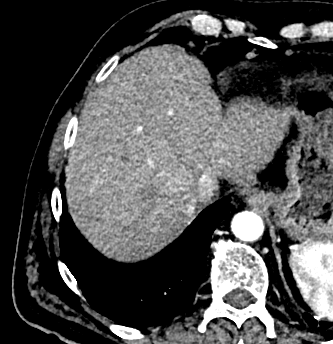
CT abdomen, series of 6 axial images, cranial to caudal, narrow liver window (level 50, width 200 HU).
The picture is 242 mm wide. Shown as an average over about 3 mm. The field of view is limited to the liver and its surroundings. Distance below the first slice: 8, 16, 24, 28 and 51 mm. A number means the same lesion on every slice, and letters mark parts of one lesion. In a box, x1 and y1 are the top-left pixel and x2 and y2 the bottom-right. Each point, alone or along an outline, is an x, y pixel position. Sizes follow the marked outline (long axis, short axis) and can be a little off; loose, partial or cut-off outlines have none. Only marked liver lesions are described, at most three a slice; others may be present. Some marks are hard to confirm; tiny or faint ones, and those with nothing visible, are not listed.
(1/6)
(1) There is a round hypoattenuating lesion in the right hepatic lobe. It is larger on the slices below. It measures about 50 HU against about 70 HU in the liver around it. Position: (150, 194).
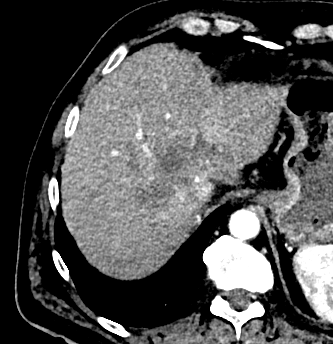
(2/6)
(1) This slice shows a large hypoattenuating mass lesion in the liver. It measures about 45 HU against about 75 HU in the liver around it. Its outline is notched, as when neighboring lesions touch. It lies at (174, 158).
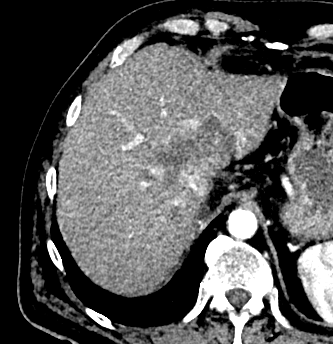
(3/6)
This slice shows two marked areas that join into one lesion outside it. (1a) Large hypoattenuating part in the liver, at (210, 141). (1b) 10 x 8 mm hypoattenuating part in the right hepatic lobe, within x1=170 y1=207 x2=180 y2=219. Part 1a's attenuation is about 50 HU; the adjacent liver is about 70 HU. It may consist of adjoining lesions.
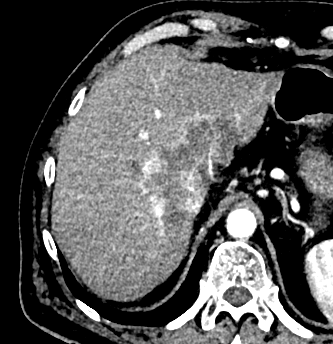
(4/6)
Two marked liver lesions are seen on this slice. (1) Large hypoattenuating lesion in the liver, at (205, 142). (2) 7 x 5 mm hypoattenuating focal lesion in the right hepatic lobe, within x1=130 y1=162 x2=138 y2=171. Lesion 1 measures about 50 HU against about 75 HU in the liver around it. It may consist of adjoining lesions.
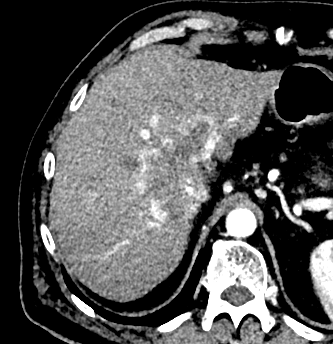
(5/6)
This slice shows three marked areas, which belong to two liver lesions. (1a) Large hypoattenuating part, in the liver, at (174, 163). (1b) Mildly hypoattenuating part, in the left hepatic lobe, abutting the liver capsule, at (226, 136). (2) Oval hypoattenuating focal lesion, 11 x 8 mm, in the right liver lobe, within x1=123 y1=158 x2=137 y2=169. Part 1a measures about 55 HU against about 80 HU in the liver around it. It could be a cluster of lesions or two adjacent lesions that have merged.
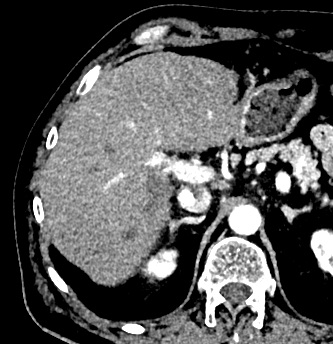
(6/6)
Two focal liver lesions are marked on this slice. (1) Hypoattenuating focal lesion mainly in the right lobe, at (155, 185). It is larger on the slices above. (3) 11 x 8 mm oval hypoattenuating lesion in the right lobe, posteriorly, within x1=123 y1=229 x2=136 y2=239. Lesion 1's attenuation is about 45 HU; the adjacent liver is about 65 HU.
Impression: These slices show three marked liver lesions in both lobes.